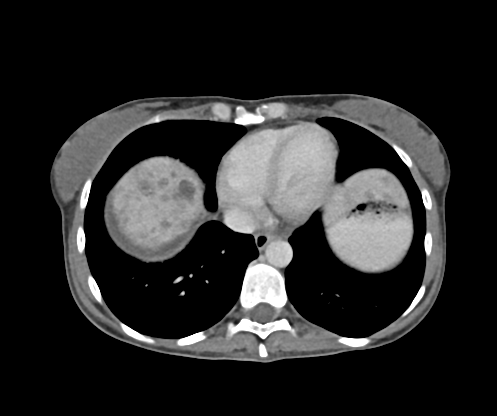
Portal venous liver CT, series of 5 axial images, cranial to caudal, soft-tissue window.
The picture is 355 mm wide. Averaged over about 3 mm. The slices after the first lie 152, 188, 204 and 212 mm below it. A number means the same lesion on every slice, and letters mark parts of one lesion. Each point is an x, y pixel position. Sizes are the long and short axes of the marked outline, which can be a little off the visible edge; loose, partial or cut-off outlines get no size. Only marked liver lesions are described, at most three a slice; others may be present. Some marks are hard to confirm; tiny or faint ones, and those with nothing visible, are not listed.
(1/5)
At least three marked liver lesions are seen on this slice. (1) Hypoattenuating lesion in the liver, at (185, 190). (2) Hypoattenuating focal lesion, in the right lobe, at (149, 188). It is larger on the slices below. (3) Hypoattenuating focal lesion, 7 mm, in the right liver lobe, at (165, 224). Lesion 3 is too small to characterize. Lesion 1 measures about 25 HU against about 95 HU in the liver around it.
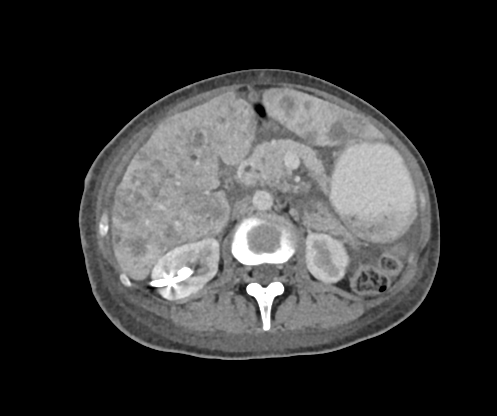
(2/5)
This slice shows at least seven marked areas that join into one lesion outside it. (2a) Large slightly hypoattenuating part, mainly in the right lobe, at (152, 182). (2b) Hypoattenuating part, in the left liver lobe, at (290, 106). (2c) Hypoattenuating part, in the left liver lobe, at (319, 133). Part 2a is hypoattenuating to the liver parenchyma by about 15 HU (85 versus 100 HU). Its outline is notched, as when neighboring lesions touch.
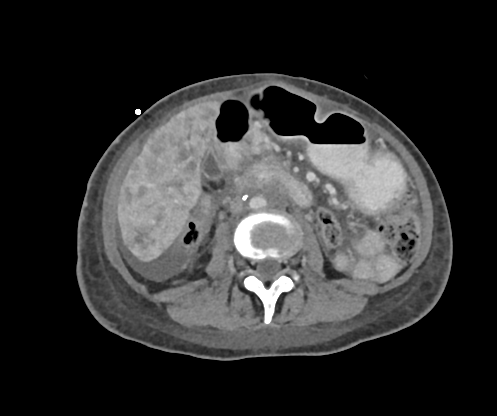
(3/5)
There are at least three marked areas on this slice; they are parts of at least two liver lesions. (2a) Large lobulated heterogeneously enhancing part mainly in the right lobe, at (174, 157). (2b) Hypoattenuating part, 23 x 20 mm, in the right hepatic lobe, at (141, 239). (4) Hypoattenuating focal lesion, 6 mm, in the right lobe, at (129, 194). Lesion 4 is too small to characterize. Part 2a ranges from about 55 to 110 HU. It may consist of adjoining lesions.
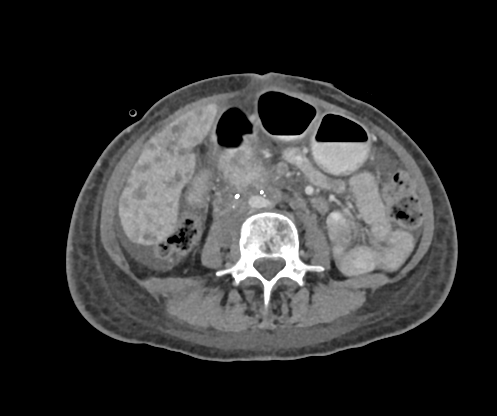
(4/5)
This slice shows two marked liver lesions. (2) Large lesion mostly in the right hepatic lobe, at (169, 153). This slice passes near its lower end. (5) 9 x 6 mm hypoattenuating lesion in the right lobe, at (147, 236). Lesion 5 is too small to characterize.
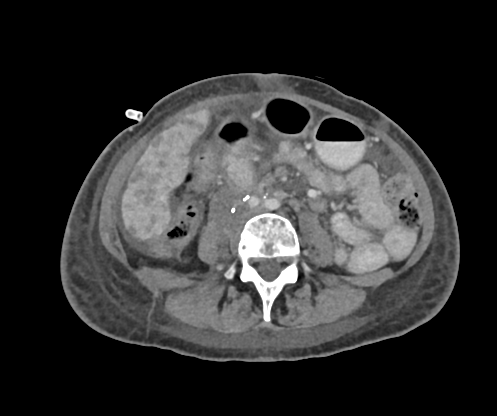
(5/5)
(2) Lesion in the right lobe. It is larger on the slices above. It lies at (169, 157).
Summary: Marked liver lesions in both lobes; areas that are separate on one slice join above or below it.